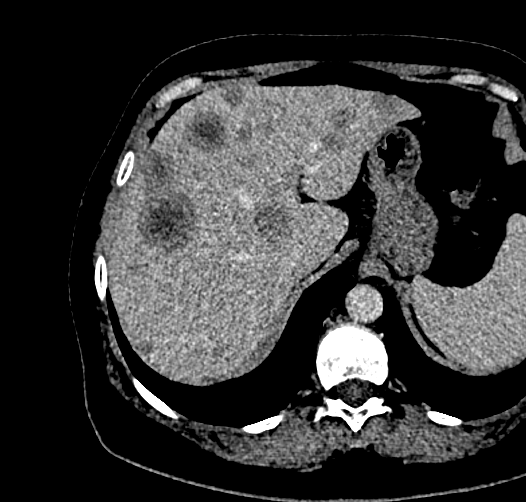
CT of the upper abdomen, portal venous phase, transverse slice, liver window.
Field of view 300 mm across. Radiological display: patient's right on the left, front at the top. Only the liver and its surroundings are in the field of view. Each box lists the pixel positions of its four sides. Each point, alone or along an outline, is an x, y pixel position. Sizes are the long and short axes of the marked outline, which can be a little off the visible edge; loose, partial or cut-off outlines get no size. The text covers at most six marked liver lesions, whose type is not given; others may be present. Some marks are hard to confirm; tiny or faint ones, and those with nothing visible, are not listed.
FINDINGS: There are at least eight marked areas on this slice; they are parts of at least six liver lesions. (1a) 58 by 34 mm hypoattenuating part in the right hepatic lobe, outline (152, 151) (166, 153) (172, 157) (177, 170) (177, 175) (172, 186) (176, 191) (186, 195) (195, 206) (195, 229) (186, 244) (174, 250) (149, 245) (144, 241) (138, 229) (139, 215) (147, 198) (145, 184) (139, 173) (139, 164) (141, 160). (1b) 26 by 24 mm round hypoattenuating, poorly enhancing part in the liver, outline (199, 111) (216, 113) (224, 121) (228, 137) (221, 147) (205, 151) (186, 144) (183, 141) (187, 121). (2) Hypoattenuating lesion, 26 by 23 mm, in the liver, outline (266, 201) (274, 201) (285, 207) (292, 217) (291, 232) (282, 240) (275, 242) (267, 241) (261, 238) (254, 230) (252, 223) (253, 211) (258, 204). (3) Faintly hypoattenuating mass lesion, in the left liver lobe, at (343, 113). (1c) Hypoattenuating part, in the liver, at (247, 132). (4) 12 by 12 mm round hypoattenuating lesion in the liver, outline (229, 87) (236, 87) (243, 96) (242, 101) (234, 107) (226, 103) (223, 98) (223, 93). Part 1a measures about 50 HU against about 80 HU in the liver around it.
Conclusion: Multiple liver lesions in both lobes. All are hypoattenuating to the liver.